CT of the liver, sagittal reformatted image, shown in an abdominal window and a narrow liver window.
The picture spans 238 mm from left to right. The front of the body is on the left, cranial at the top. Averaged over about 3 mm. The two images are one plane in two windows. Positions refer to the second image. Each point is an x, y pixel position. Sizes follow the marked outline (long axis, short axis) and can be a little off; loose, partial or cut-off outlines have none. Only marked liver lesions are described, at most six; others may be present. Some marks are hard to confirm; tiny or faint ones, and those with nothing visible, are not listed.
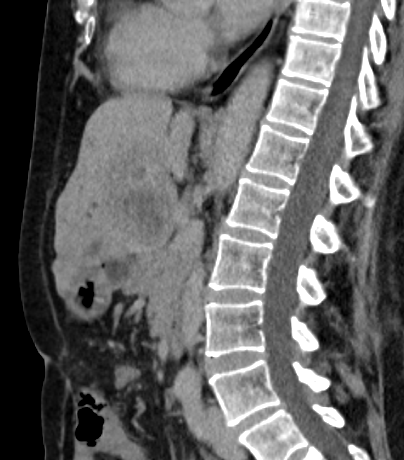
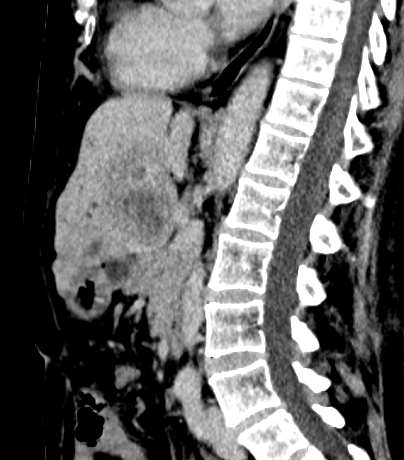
- Findings: There is a hypoattenuating mass lesion mostly in the left hepatic lobe, measuring about 62 x 42 mm.
- Appearance: It measures about 55 HU against about 75 HU in the liver around it. It is heterogeneous, ranging from about 25 to 75 HU.
- Impression: Hypoattenuating mass lesion mostly in the left hepatic lobe, up to 6.2 cm here.